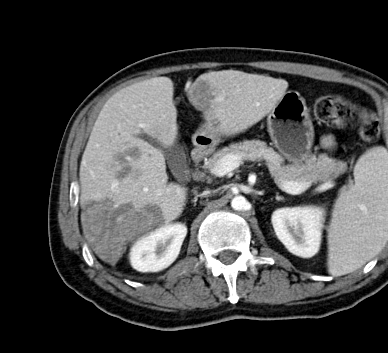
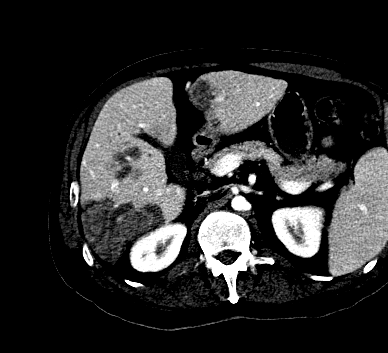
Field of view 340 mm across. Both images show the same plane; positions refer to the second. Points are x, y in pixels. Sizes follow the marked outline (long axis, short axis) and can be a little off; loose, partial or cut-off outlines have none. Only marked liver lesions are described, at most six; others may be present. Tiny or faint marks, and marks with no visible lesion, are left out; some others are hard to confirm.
Abdominal CT, axial slice, soft-tissue window, then liver window.
{"findings": "One marked liver lesion appears as three separate parts on this slice. (1a) 72 x 50 mm hypoattenuating part in the right liver lobe, at (108, 227). (1b) Oval hypoattenuating part, 30 x 21 mm, in the left hepatic lobe, subcapsular, at (202, 94). (1c) Lobulated hypoattenuating part in the right lobe, 33 x 25 mm overall, at (123, 159).", "appearance": "Part 1a measures about 65 HU against about 130 HU in the liver around it."}